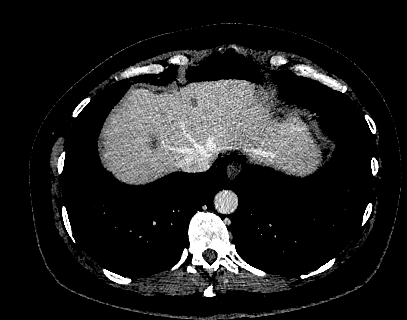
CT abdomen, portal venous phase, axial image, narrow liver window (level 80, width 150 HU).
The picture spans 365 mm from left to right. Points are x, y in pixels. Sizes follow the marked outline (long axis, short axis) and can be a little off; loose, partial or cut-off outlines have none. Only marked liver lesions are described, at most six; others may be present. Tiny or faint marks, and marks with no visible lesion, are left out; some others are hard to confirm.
Two focal liver lesions are marked on this slice. (1) 14 by 11 mm hypoattenuating lesion in the liver, at (153, 141). (2) Hypoattenuating lesion, 8 mm, in the left liver lobe, at (193, 102). At this size, lesion 2 is too small to characterize. Lesion 1 is hypoattenuating to the liver parenchyma by about 30 HU (65 versus 95 HU).